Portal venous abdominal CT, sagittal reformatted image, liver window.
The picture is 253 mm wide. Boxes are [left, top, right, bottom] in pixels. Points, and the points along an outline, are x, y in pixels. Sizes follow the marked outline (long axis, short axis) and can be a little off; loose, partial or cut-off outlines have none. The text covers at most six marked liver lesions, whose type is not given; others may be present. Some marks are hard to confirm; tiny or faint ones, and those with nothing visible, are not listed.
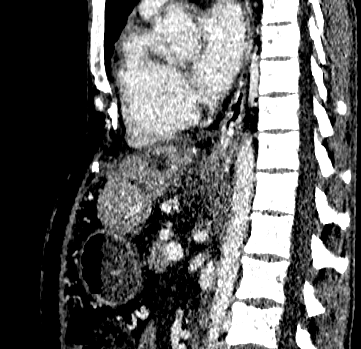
- Findings: There is a hypoattenuating, poorly enhancing focal lesion in the left hepatic lobe, measuring about 1.6 x 1.3 cm.
- Appearance: It is hypoattenuating to the liver parenchyma by about 45 HU (40 versus 85 HU).
- Position: [148, 154, 169, 170].
- Impression: Hypoattenuating, poorly enhancing focal lesion in the left hepatic lobe, up to 1.6 cm here.